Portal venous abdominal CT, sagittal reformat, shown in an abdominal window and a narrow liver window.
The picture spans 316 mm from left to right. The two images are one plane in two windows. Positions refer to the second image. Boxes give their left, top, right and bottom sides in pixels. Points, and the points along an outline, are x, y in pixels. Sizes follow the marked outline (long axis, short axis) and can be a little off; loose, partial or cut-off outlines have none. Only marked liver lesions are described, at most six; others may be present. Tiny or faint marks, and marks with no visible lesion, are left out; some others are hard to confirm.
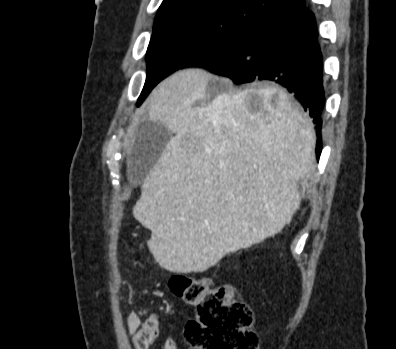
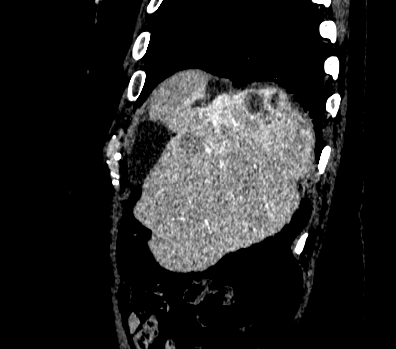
At least two marked liver lesions are seen on this plane. (1) Lobulated hypoattenuating, poorly enhancing lesion in the right lobe, posteriorly, 27 by 20 mm overall, outline (253, 90) (260, 91) (267, 98) (276, 94) (276, 102) (273, 104) (267, 102) (264, 108) (259, 113) (253, 114) (248, 112) (245, 105) (245, 98) (246, 94) (249, 91). (2) 22 by 19 mm rounded hypoattenuating lesion in the right lobe, outline (191, 129) (196, 129) (198, 131) (201, 142) (200, 147) (196, 152) (189, 154) (183, 152) (180, 149) (178, 145) (178, 140) (185, 131). Lesion 1's attenuation is about 55 HU; the adjacent liver is about 105 HU. Its outline is notched, as when neighboring lesions touch.